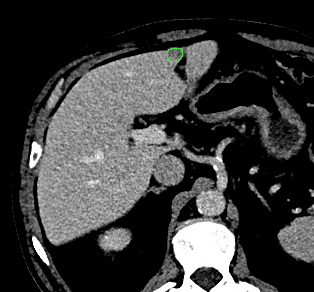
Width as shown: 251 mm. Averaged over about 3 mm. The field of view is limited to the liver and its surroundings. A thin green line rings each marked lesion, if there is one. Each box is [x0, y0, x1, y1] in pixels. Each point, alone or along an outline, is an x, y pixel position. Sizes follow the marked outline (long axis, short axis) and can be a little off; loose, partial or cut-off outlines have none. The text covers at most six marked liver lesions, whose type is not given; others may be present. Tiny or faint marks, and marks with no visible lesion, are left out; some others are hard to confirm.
Liver CT, transverse slice, liver window.
A hypoattenuating lesion is seen in the left lobe, subcapsular; it measures about 1.2 x 1.0 cm on this slice. Its attenuation is about 65 HU; the adjacent liver is about 90 HU.